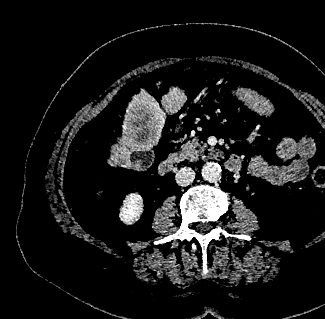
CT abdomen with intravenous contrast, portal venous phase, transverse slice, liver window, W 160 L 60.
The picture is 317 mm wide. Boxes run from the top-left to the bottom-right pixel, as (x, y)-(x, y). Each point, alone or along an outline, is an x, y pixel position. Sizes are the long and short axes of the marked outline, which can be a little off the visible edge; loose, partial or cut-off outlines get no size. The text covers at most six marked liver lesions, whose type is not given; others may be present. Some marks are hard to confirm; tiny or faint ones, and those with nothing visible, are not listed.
- Findings: A hypoattenuating mass is seen in the liver, subcapsular; it measures about 42 x 33 mm on this slice.
- Appearance: It measures about 60 HU against about 80 HU in the liver around it.
- Position: Its edge follows (135, 105) (145, 105) (147, 106) (161, 122) (158, 137) (156, 141) (152, 144) (145, 145) (138, 143) (134, 140) (128, 131) (126, 121) (127, 114) (129, 109) (132, 106).
- Impression: Hypoattenuating mass, 4.2 cm, in the liver.